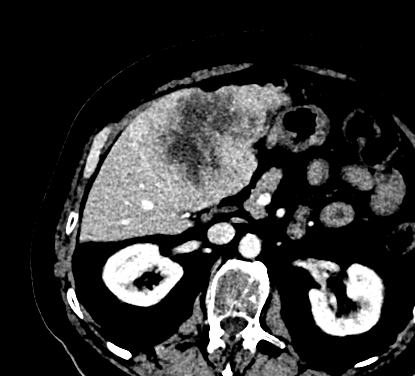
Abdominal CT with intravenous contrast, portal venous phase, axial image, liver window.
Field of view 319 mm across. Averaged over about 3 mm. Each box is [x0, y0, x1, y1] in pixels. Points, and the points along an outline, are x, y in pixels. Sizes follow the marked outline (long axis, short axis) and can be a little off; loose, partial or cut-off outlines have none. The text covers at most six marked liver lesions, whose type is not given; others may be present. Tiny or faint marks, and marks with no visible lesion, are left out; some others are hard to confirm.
{"findings": "This slice shows a large lobulated hypoattenuating lesion mostly in the left hepatic lobe.", "appearance": "It is hypoattenuating to the liver parenchyma by about 40 HU (55 versus 95 HU). It is partially enhancing, ranging from about 25 to 90 HU. Its outline is notched, as when neighboring lesions touch.", "position": "(197, 126).", "impression": "Large lobulated hypoattenuating lesion mostly in the left hepatic lobe."}